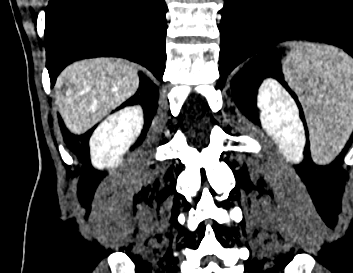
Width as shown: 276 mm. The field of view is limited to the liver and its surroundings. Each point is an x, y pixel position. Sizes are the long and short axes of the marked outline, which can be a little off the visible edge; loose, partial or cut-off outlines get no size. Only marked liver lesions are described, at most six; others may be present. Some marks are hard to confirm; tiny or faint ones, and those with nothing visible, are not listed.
CT of the upper abdomen, portal venous phase, coronal reformat, liver window.
{"findings": "A hypoattenuating lesion is seen in the right hepatic lobe.", "appearance": "It is hypoattenuating to the liver parenchyma by about 30 HU (85 versus 115 HU).", "position": "(66, 86).", "impression": "Hypoattenuating lesion in the right hepatic lobe on this plane."}